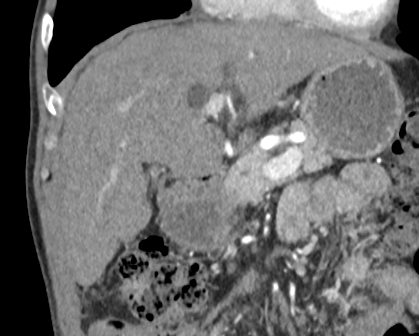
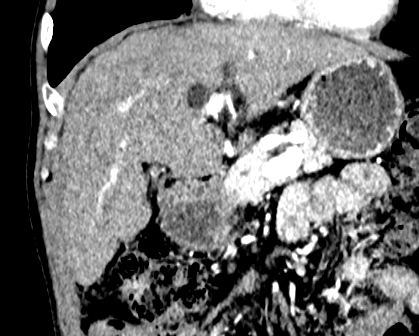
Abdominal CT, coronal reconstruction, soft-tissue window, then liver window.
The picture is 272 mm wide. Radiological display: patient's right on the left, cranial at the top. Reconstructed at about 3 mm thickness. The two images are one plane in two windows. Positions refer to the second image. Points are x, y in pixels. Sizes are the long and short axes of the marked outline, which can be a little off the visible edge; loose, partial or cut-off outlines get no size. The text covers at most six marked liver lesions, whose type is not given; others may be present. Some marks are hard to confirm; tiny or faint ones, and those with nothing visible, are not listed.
Description: There is a hypoattenuating lesion in the liver, measuring about 1.8 x 1.5 cm. Its attenuation is about 10 HU; the adjacent liver is about 65 HU.
Impression: Hypoattenuating lesion in the liver, up to 1.8 cm here.